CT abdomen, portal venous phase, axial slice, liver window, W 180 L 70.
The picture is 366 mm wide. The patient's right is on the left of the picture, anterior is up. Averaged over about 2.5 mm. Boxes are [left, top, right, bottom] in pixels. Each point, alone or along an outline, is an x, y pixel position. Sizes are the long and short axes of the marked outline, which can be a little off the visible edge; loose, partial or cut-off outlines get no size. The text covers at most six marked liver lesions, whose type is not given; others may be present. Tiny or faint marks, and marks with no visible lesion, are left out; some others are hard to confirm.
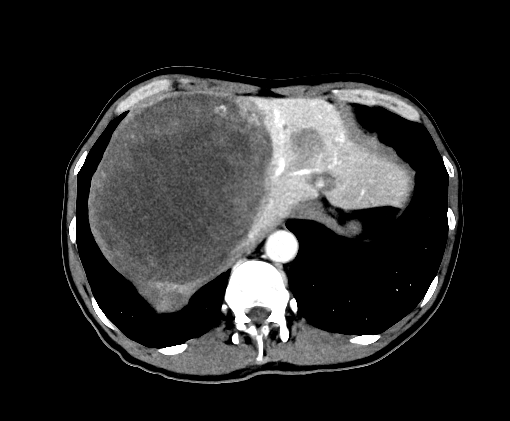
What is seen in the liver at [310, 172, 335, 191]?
Oval hypoattenuating focal lesion in the left liver lobe, about 19 by 15 mm. It measures about 80 HU against about 115 HU in the liver around it.
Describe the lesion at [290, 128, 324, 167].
Hypoattenuating mass in the left liver lobe, about 30 by 26 mm. It is hypoattenuating to the liver parenchyma by about 35 HU (90 versus 125 HU).
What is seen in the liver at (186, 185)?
Large poorly enhancing, hypoattenuating mass lesion in the liver. It measures about 40 HU against about 80 HU in the liver around it.